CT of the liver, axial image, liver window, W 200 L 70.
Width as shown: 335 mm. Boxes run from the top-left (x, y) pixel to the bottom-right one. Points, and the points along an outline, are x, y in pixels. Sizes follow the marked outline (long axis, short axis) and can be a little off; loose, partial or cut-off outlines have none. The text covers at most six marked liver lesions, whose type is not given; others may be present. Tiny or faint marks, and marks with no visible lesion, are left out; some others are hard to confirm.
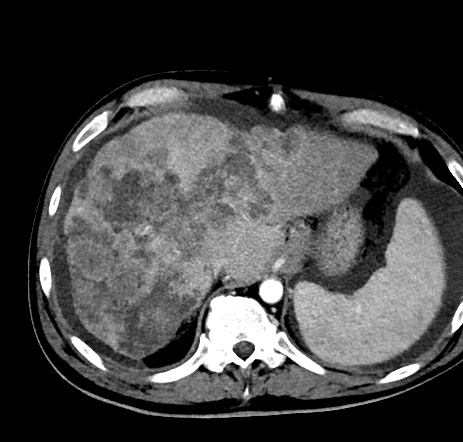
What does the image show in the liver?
This slice shows three marked areas, which belong to two liver lesions. (1a) Large hypoattenuating part, in the liver, at (115, 300). (1b) Mildly hypoattenuating part in the left hepatic lobe, at (287, 143). (2) Hypoattenuating lesion, 1.0 x 0.8 cm, in the right hepatic lobe, within (78, 184) to (88, 196).
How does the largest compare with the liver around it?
Part 1a's attenuation is about 55 HU; the adjacent liver is about 85 HU. It may consist of adjoining lesions.